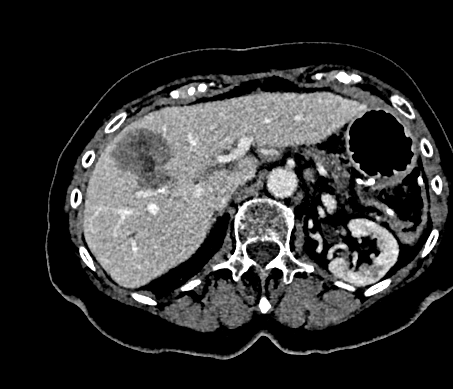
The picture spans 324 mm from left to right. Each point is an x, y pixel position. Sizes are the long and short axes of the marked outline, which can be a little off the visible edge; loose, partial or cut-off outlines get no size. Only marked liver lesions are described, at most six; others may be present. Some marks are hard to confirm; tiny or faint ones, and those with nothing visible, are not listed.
CT of the upper abdomen with intravenous contrast, portal venous phase, axial slice, liver window.
{"findings": "There is a hypoattenuating, poorly enhancing lesion in the right hepatic lobe, measuring about 48 x 38 mm.", "appearance": "Its attenuation is about 60 HU; the adjacent liver is about 105 HU.", "impression": "Hypoattenuating, poorly enhancing lesion in the right hepatic lobe, 4.8 cm on this slice."}